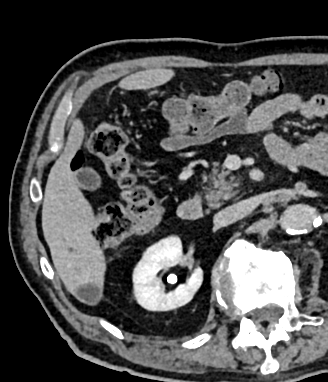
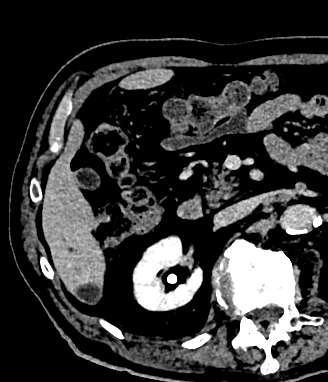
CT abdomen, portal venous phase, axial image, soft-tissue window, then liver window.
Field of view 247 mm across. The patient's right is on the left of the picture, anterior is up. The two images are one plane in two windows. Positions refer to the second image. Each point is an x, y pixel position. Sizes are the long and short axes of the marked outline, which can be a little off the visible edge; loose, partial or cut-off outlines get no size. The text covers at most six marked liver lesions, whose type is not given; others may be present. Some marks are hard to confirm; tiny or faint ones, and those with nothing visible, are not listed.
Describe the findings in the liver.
A hypoattenuating lesion is seen in the right lobe, posteriorly; it measures about 18 x 15 mm on this slice.
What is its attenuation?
It measures about 20 HU against about 105 HU in the liver around it.